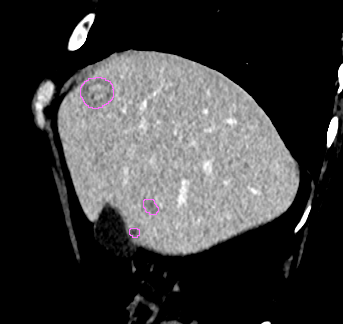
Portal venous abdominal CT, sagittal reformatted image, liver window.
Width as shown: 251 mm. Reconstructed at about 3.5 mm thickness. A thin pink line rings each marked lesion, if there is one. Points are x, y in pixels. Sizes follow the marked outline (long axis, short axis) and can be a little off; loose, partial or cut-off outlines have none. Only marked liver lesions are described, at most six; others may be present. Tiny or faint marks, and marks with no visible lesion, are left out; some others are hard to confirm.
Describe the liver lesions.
Three focal liver lesions are marked on this plane. (1) Round mildly hypoattenuating focal lesion, 24 x 22 mm, in the liver, at (96, 92). (2) 12 x 8 mm ovoid hypoattenuating lesion in the right lobe, at (150, 207). (3) 7 mm hypoattenuating lesion in the right lobe, at (134, 232). At this size, lesion 3 is too small to characterize.
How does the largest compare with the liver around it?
Lesion 1's attenuation is about 90 HU; the adjacent liver is about 100 HU.